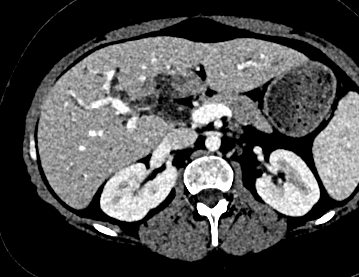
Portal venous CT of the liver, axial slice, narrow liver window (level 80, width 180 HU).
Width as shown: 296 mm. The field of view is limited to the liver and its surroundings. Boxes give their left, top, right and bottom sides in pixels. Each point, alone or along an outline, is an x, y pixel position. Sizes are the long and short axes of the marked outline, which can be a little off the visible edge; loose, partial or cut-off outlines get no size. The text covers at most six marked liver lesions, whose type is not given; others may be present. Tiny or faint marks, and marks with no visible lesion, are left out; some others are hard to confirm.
Hypoattenuating lesion in the liver, abutting the liver capsule. Its attenuation is about 55 HU; the adjacent liver is about 90 HU. It enhances only in part, measuring from about 15 to 85 HU. Location on the image: (164, 86).